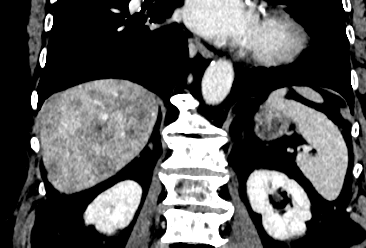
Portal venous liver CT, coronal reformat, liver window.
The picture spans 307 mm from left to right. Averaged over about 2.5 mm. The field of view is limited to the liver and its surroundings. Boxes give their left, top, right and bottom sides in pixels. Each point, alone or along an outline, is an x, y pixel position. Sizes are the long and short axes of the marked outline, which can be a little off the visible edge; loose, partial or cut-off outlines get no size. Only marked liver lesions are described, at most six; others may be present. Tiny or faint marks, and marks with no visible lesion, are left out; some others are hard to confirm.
Findings: At least three marked liver lesions are seen on this plane. (1) Large lobulated mildly hypoattenuating lesion, mostly in the right hepatic lobe, at (131, 118). (2) 2.0 x 1.9 cm rounded hypoattenuating focal lesion in the right hepatic lobe, subcapsular, outline (98, 156) (104, 156) (109, 158) (113, 163) (114, 167) (114, 170) (111, 174) (103, 176) (102, 178) (93, 173) (93, 161) (94, 158). (3) Hypoattenuating lesion, 1.4 x 1.3 cm, in the right hepatic lobe, subcapsular, outline (51, 160) (56, 161) (59, 164) (60, 168) (59, 173) (54, 175) (50, 175) (46, 168) (46, 164). Lesion 1 is hypoattenuating to the liver parenchyma by about 15 HU (80 versus 95 HU). It may consist of adjoining lesions.
Summary: Multiple liver lesions in the right lobe. All are hypoattenuating to the liver.